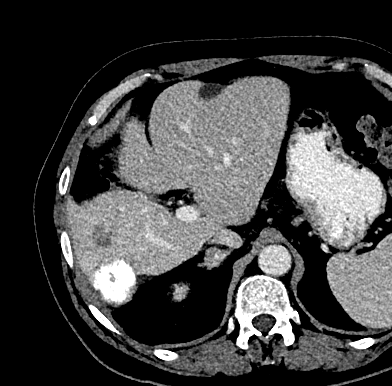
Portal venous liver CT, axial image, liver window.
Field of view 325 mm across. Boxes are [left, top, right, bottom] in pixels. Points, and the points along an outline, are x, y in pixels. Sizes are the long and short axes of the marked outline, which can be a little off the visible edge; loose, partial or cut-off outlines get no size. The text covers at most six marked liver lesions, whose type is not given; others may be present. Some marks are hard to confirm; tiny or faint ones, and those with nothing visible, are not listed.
FINDINGS: Three marked liver lesions are seen on this slice. (1) Heterogeneous mass lesion, in the right hepatic lobe, toward the back, subcapsular, at (117, 281). This slice passes near its lower end. (2) 20 by 14 mm hypoattenuating focal lesion in the left lobe, subcapsular, within [199, 82, 221, 99]. (3) Hypoattenuating lesion, 19 by 13 mm, in the right lobe, within [93, 226, 110, 246]. A markedly hyperattenuating focus of over 300 HU lies within lesion 1 at (103, 281).
IMPRESSION: Three liver lesions in both lobes on this slice.